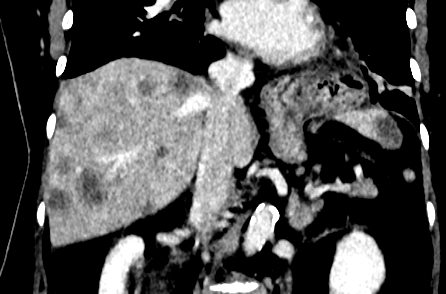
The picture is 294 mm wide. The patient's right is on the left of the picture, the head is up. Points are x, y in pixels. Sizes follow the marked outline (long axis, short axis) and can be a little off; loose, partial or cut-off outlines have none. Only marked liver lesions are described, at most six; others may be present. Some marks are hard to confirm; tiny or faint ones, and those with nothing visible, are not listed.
Liver CT with intravenous contrast, portal venous phase, coronal reconstruction, liver window, W 180 L 70.
At least seven marked liver lesions are seen on this plane. (1) Hypoattenuating lesion in the right hepatic lobe, 4.3 x 3.8 cm overall, at (88, 186). (2) 2.4 x 1.8 cm ovoid hypoattenuating lesion in the liver, abutting the liver capsule, at (183, 84). (3) Ovoid hypoattenuating, poorly enhancing lesion, 2.4 x 1.4 cm, in the left hepatic lobe, at (391, 138). (4) Hypoattenuating lesion, in the right lobe, at (146, 87). Only its margin lies in this plane. (5) Hypoattenuating, poorly enhancing lesion in the right lobe, subcapsular, at (148, 207). (6) 0.8 cm hypoattenuating focal lesion in the right lobe, at (162, 152). Lesion 6 is too small to characterize. Lesion 1's attenuation is about 55 HU; the adjacent liver is about 95 HU. It enhances only in part, measuring from about 30 to 90 HU. Its outline is notched, as when neighboring lesions touch.